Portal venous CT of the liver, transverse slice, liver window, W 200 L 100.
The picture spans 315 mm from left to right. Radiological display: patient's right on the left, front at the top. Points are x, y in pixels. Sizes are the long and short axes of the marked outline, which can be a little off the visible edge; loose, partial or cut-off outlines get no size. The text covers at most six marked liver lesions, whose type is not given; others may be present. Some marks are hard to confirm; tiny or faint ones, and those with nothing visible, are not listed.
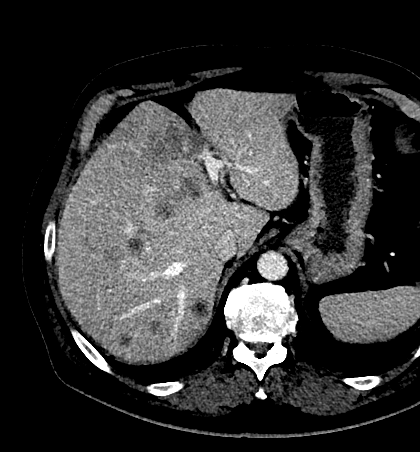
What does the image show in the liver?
Six focal liver lesions are marked on this slice. (1) Large hypoattenuating mass lesion in the liver, at (170, 142). (2) Rounded poorly enhancing, hypoattenuating focal lesion, 15 by 14 mm, in the right lobe, posteriorly, at (200, 308). (3) 12 by 11 mm round hypoattenuating, poorly enhancing focal lesion in the right lobe, at (135, 244). (4) Rounded hypoattenuating, poorly enhancing focal lesion, 10 by 9 mm, in the right liver lobe, toward the back, at (125, 340). (5) 9 mm hypoattenuating focal lesion in the right lobe, posteriorly, at (155, 326). (6) Hypoattenuating lesion, in the right liver lobe, at (110, 256). It is larger on the slices above. At this size, lesion 5 is too small to characterize.
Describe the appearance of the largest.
Lesion 1 is hypoattenuating to the liver parenchyma by about 20 HU (90 versus 110 HU). It could be a cluster of lesions or two adjacent lesions that have merged.